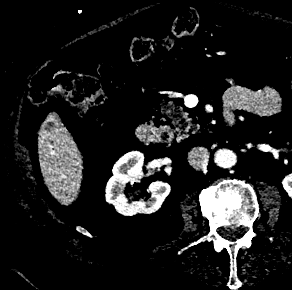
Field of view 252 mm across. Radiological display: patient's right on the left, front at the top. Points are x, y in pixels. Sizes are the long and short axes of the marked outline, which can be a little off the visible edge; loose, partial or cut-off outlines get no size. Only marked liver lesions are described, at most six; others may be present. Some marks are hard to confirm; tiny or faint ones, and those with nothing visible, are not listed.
CT abdomen, portal venous phase, transverse slice, liver window.
FINDINGS: Hypoattenuating lesion in the right liver lobe, about 10 x 8 mm. It measures about 65 HU against about 105 HU in the liver around it. Location on the image: (49, 125).
Conclusion: Hypoattenuating lesion in the right liver lobe, 1.0 cm on this slice.